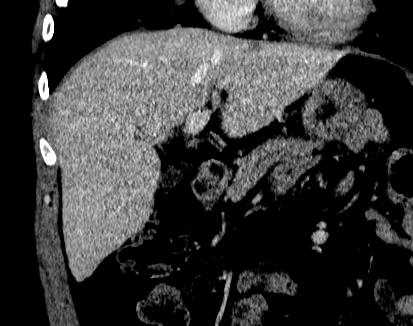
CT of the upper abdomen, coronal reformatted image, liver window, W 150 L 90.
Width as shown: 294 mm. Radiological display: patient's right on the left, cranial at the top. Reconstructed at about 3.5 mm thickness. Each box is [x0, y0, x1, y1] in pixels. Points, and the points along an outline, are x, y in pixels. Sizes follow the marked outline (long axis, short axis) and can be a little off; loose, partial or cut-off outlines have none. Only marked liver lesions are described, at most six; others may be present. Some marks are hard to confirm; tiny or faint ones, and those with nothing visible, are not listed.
On this image: This plane shows a hypoattenuating focal lesion in the left liver lobe, abutting the liver capsule, about 9 by 7 mm. Outline: 254,39 260,44 260,47 257,50 251,48 249,44 249,42 253,41.
Summary: Hypoattenuating focal lesion, 9 mm, in the left liver lobe.